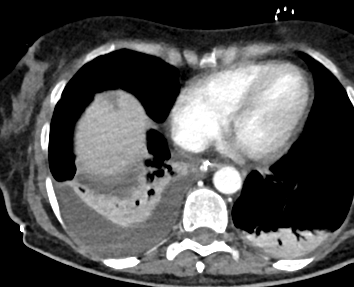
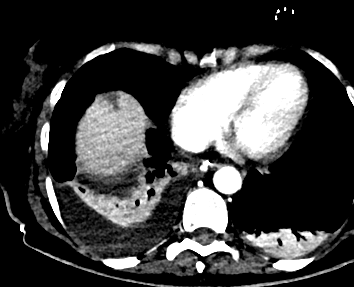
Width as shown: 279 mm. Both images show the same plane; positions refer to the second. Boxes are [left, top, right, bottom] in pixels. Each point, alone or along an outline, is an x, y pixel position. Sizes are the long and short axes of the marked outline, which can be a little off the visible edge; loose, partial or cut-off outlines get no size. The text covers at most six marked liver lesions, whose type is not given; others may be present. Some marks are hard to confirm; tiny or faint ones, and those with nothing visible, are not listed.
Portal venous liver CT, axial slice, shown in an abdominal window and a narrow liver window.
- Findings: Hypoattenuating lesion in the right lobe, anteriorly. This slice passes near its upper end.
- Appearance: It is hypoattenuating to the liver parenchyma by about 55 HU (65 versus 120 HU).
- Position: (112, 99).
- Impression: Hypoattenuating lesion in the right lobe.